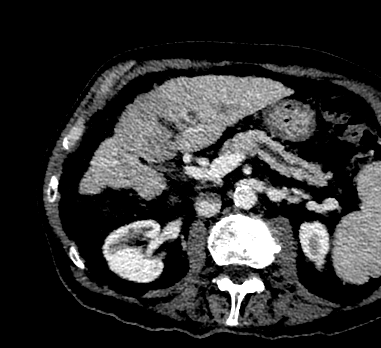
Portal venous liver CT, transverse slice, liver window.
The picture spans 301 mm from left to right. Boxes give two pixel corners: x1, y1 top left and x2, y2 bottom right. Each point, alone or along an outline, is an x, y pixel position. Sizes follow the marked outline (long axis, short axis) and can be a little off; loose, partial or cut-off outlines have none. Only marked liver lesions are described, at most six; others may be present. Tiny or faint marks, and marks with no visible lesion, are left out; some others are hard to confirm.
This slice shows two marked liver lesions. (1) Lesion with heterogeneous enhancement, in the liver, at (160, 142). (2) Hypoattenuating lesion, in the liver, at (191, 118).